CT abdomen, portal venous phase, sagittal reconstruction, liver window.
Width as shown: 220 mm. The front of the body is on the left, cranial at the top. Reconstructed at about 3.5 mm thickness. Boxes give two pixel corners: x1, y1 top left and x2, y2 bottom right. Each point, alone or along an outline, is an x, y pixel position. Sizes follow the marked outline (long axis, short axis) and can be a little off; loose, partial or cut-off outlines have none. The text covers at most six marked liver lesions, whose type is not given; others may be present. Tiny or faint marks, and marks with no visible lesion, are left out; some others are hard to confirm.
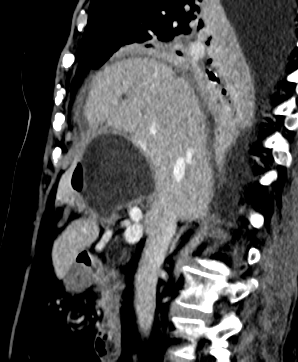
FINDINGS: Two focal liver lesions are marked on this plane. (1) 64 by 60 mm hypoattenuating lesion in the liver, outline 105,131 132,140 132,144 146,157 152,175 148,194 141,194 126,204 118,205 110,210 107,217 92,212 82,192 75,190 71,180 90,138. (2) 4 mm hypoattenuating focal lesion in the liver, outline 122,95 125,95 125,98 121,98. Lesion 2 is too small to characterize. Lesion 1 measures about 20 HU against about 80 HU in the liver around it.
IMPRESSION: Two liver lesions, the largest 6.4 cm on this plane.